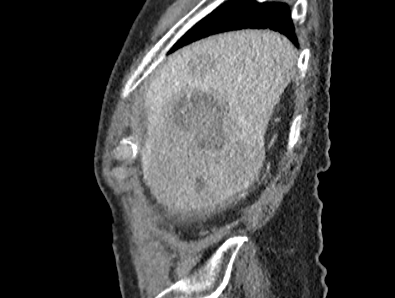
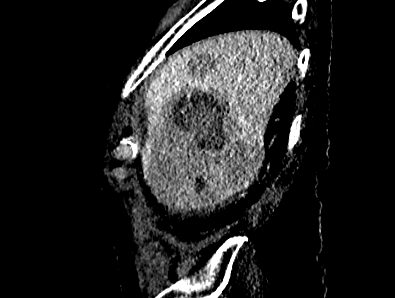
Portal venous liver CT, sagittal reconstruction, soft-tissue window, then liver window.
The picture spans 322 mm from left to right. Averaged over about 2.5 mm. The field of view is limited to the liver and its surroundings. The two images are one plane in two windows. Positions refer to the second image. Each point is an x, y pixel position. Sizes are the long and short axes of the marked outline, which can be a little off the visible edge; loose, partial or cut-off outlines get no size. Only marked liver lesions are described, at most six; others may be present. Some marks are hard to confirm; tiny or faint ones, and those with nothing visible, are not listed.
{"findings": "Two focal liver lesions are marked on this plane. (1) Large hypoattenuating lesion, in the right hepatic lobe, at (189, 159). (2) 21 x 18 mm hypoattenuating lesion in the right lobe, at (199, 66).", "appearance": "Lesion 1's attenuation is about 75 HU; the adjacent liver is about 110 HU. It is partially enhancing, ranging from about 35 to 105 HU.", "impression": "Multiple liver lesions in the right lobe."}